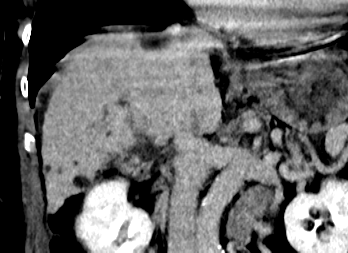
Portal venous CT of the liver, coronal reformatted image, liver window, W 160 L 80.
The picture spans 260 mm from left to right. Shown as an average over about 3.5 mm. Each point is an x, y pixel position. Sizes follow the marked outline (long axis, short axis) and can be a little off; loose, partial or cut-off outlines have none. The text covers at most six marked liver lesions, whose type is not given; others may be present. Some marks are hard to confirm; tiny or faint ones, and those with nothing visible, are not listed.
FINDINGS: At least three marked liver lesions are seen on this plane. (1) Oval hypoattenuating lesion in the liver, at (149, 41). Only its margin lies in this plane. (2) Hypoattenuating lesion, 1.2 x 1.0 cm, in the right hepatic lobe, at (80, 181). (3) 0.5 cm hypoattenuating lesion in the right liver lobe, at (47, 168). Lesion 3 is too small to characterize. Lesion 1's attenuation is about 20 HU; the adjacent liver is about 100 HU.
Impression: Multiple liver lesions. All are hypoattenuating to the liver.